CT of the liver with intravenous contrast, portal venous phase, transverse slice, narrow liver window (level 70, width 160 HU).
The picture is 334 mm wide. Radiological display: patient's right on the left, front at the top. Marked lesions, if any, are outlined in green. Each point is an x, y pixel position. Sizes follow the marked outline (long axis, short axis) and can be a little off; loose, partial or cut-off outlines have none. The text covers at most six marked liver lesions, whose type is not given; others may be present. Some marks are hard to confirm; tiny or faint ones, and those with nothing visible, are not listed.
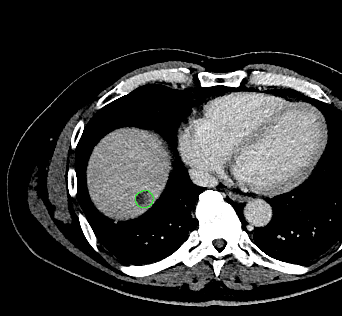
On this image: There is a round hypoattenuating, poorly enhancing lesion in the right liver lobe, measuring about 1.7 x 1.6 cm. It measures about 40 HU against about 80 HU in the liver around it.
Summary: Round hypoattenuating, poorly enhancing lesion in the right liver lobe, up to 1.7 cm here.